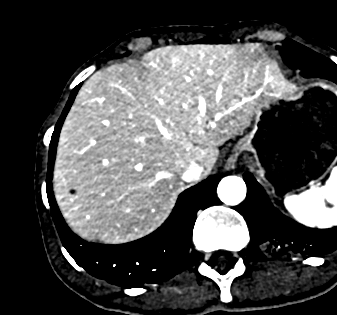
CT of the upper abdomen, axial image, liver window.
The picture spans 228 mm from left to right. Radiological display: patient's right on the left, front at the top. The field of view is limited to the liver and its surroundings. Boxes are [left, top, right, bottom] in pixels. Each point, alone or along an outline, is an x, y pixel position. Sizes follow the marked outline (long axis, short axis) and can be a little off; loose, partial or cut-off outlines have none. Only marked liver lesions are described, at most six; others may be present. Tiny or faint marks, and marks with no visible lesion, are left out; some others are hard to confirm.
Findings: Hypoattenuating focal lesion in the right lobe, about 0.5 cm. It is too small to characterize. Its bounding box is [69, 188, 76, 194].
Conclusion: Hypoattenuating focal lesion, 5 mm, in the right lobe.